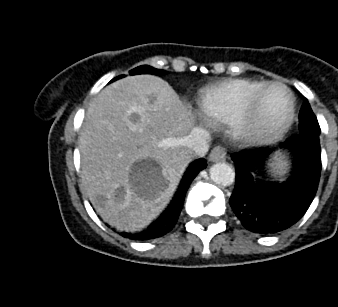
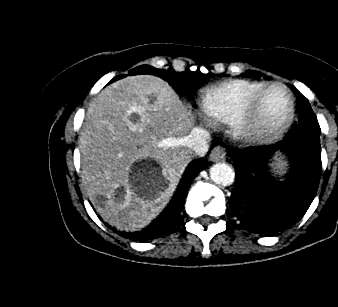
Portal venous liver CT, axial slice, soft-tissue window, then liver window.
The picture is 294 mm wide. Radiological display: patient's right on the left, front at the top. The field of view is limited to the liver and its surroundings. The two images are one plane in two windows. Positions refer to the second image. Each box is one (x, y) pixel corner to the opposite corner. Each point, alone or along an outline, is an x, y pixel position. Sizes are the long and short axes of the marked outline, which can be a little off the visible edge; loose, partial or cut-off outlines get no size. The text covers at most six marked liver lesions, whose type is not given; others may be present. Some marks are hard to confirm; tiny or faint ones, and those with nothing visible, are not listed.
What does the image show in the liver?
Five marked liver lesions are seen on this slice. (1) Hypoattenuating, poorly enhancing mass lesion, 37 by 36 mm, mainly in the right lobe, outline 143,158 152,158 157,161 160,164 163,173 169,181 168,186 165,190 155,198 149,200 138,197 129,188 128,176 130,168 135,161. (2) 15 by 12 mm hypoattenuating, poorly enhancing focal lesion in the right lobe, posteriorly, outline 122,186 126,189 125,199 122,202 116,202 114,201 112,197 113,193 117,188. (3) 13 by 11 mm rounded hypoattenuating, poorly enhancing lesion in the right hepatic lobe, toward the back, outline 98,194 103,195 107,198 106,204 102,207 96,205 93,200 93,198. (4) Hypoattenuating, poorly enhancing focal lesion, in the liver, at (135, 118). (5) Hypoattenuating focal lesion, 8 mm, in the liver, outline 150,95 155,96 155,100 153,102 149,101 148,97.
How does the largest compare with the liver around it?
Lesion 1 is hypoattenuating to the liver parenchyma by about 50 HU (40 versus 90 HU).